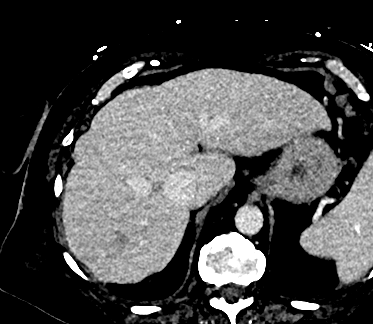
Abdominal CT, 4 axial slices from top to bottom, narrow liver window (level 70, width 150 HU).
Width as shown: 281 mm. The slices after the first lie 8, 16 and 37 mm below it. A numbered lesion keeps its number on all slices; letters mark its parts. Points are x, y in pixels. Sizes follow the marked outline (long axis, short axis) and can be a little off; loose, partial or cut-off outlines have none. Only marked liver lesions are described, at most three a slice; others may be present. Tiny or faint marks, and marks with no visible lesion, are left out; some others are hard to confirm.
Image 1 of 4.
(1) A rounded hypoattenuating focal lesion is seen in the right lobe, posteriorly. It is larger on the slices below. It measures about 65 HU against about 90 HU in the liver around it. Position: (121, 240).
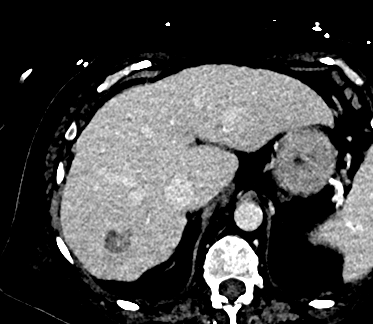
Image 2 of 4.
(1) This slice shows a round hypoattenuating focal lesion in the right hepatic lobe, toward the back, about 22 x 19 mm. Its attenuation is about 60 HU; the adjacent liver is about 95 HU.
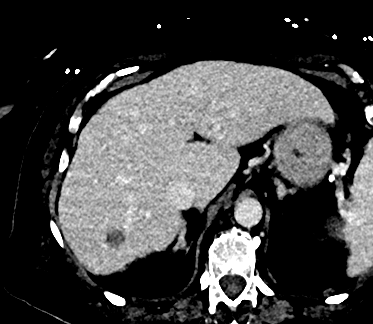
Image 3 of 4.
(1) Hypoattenuating lesion in the right liver lobe, toward the back, about 16 x 14 mm. It is hypoattenuating to the liver parenchyma by about 45 HU (50 versus 95 HU).
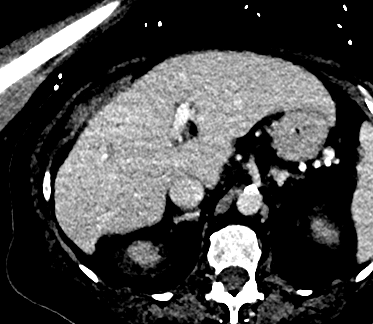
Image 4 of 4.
No liver lesion is outlined on this slice.
Impression: One liver lesion is marked in the scan in the right lobe. It has a longest axial diameter of 23 mm over all slices, spans 24 mm from top to bottom and holds about 4.3 mL.